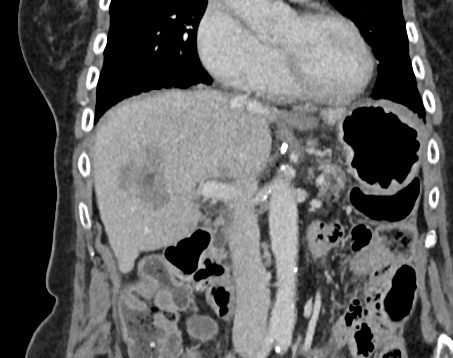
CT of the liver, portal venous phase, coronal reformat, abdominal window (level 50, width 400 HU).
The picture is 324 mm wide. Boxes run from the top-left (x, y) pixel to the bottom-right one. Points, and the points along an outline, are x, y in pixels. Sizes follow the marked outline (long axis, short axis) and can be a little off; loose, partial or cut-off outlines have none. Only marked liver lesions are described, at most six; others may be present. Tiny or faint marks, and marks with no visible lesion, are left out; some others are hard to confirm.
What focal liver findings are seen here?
This plane shows a hypoattenuating lesion in the right liver lobe, about 46 x 35 mm.
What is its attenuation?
It measures about 70 HU against about 105 HU in the liver around it. It is partially enhancing, ranging from about 35 to 95 HU.
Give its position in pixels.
Position: (119, 147) to (169, 209).